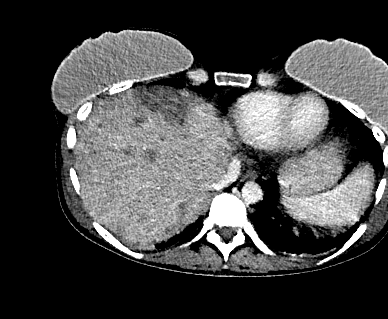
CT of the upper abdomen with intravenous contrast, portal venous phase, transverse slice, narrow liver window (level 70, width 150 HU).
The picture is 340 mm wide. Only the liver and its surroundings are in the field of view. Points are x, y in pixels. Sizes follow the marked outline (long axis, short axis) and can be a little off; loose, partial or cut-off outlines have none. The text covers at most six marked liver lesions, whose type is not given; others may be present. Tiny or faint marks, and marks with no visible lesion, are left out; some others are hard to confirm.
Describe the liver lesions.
This slice shows four marked areas, which belong to three liver lesions. (1a) Oval poorly enhancing, hypoattenuating part in the liver, at (169, 105). It is larger on the slices below. (1b) Hypoattenuating, poorly enhancing part in the right hepatic lobe, at (138, 120). This slice passes near its upper end. (2) Hypoattenuating lesion, in the liver, at (183, 206). (3) Hypoattenuating lesion, in the right hepatic lobe, at (151, 155). This slice passes near its lower end.
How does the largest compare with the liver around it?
Part 1a's attenuation is about 50 HU; the adjacent liver is about 80 HU.